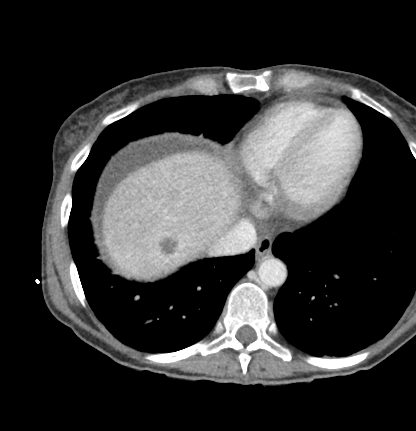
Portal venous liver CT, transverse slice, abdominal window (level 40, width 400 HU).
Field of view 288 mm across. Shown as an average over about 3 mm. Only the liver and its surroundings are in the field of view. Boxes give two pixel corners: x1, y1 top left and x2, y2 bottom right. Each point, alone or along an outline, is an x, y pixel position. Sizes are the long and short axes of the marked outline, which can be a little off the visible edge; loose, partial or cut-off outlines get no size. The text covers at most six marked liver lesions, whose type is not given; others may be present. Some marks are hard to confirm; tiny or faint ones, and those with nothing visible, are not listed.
Description: A rounded poorly enhancing, hypoattenuating lesion is seen in the right lobe; it measures about 1.2 x 1.1 cm on this slice. It measures about 45 HU against about 130 HU in the liver around it. It is well circumscribed. It lies within x1=160 y1=238 x2=176 y2=253.
IMPRESSION: Rounded poorly enhancing, hypoattenuating lesion, 1.2 cm, in the right lobe.